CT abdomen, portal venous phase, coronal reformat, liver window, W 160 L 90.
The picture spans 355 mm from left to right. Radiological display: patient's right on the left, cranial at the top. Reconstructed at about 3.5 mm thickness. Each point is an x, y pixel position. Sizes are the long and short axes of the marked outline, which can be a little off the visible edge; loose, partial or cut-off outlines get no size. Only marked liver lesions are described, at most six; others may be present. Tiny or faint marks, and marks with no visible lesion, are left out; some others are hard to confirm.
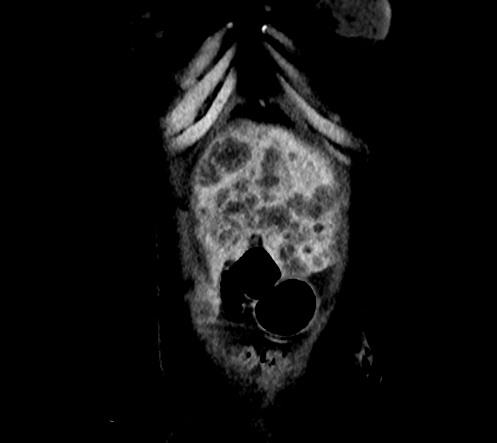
This plane shows at least three marked areas, which belong to at least two liver lesions. (1a) Large hypoattenuating part in the left lobe, at (263, 202). (1b) Hypoattenuating part, 7 mm, in the left lobe, at (292, 155). (2) Hypoattenuating lesion, 5 mm, in the left hepatic lobe, at (316, 262). Lesion 2 is too small to characterize. Part 1a is hypoattenuating to the liver parenchyma by about 30 HU (70 versus 100 HU). It enhances unevenly, from about 40 to 105 HU. Its outline is notched, as when neighboring lesions touch.